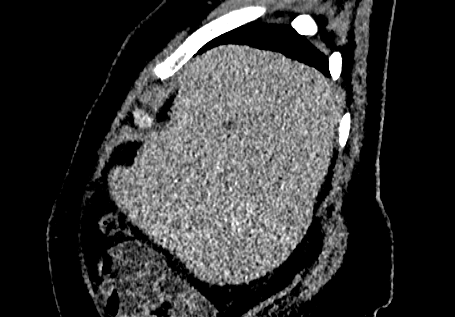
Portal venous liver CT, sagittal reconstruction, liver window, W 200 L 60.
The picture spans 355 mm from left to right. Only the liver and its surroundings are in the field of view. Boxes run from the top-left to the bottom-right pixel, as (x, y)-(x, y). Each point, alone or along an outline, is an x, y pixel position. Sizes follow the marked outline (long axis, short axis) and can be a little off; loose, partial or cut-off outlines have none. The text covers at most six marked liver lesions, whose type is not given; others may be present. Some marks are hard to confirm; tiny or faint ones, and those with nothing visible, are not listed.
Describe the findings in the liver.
This plane shows a hypoattenuating lesion in the right hepatic lobe, about 9 x 7 mm. At this size it is too small to characterize.
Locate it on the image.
It lies within (224, 120)-(234, 128).